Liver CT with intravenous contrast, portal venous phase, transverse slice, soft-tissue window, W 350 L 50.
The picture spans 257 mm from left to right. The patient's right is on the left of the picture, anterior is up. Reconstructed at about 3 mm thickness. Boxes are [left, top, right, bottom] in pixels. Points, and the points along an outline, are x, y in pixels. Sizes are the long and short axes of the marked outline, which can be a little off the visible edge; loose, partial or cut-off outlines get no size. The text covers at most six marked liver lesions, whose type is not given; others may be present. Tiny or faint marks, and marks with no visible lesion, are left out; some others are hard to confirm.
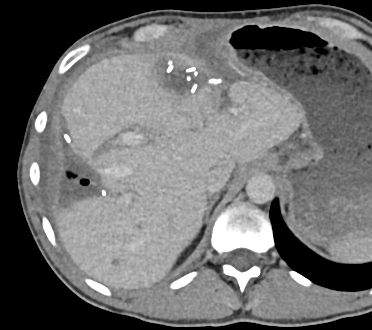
On this image: A hypoattenuating lesion is seen in the right hepatic lobe, toward the back; it measures about 6 mm on this slice. At this size it is too small to characterize. Its bounding box is [112, 258, 119, 265].
Conclusion: Hypoattenuating lesion in the right hepatic lobe, up to 6 mm here.